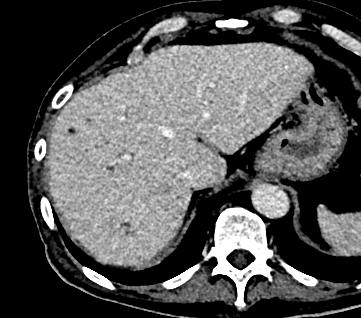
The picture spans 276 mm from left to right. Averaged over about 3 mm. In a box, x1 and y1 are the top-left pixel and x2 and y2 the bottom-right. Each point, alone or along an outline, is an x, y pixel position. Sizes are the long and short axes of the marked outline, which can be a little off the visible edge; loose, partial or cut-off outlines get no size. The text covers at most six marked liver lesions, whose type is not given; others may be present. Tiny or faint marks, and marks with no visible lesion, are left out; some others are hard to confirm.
Abdominal CT with intravenous contrast, portal venous phase, transverse slice, narrow liver window (level 80, width 150 HU).
Findings: There is a hypoattenuating focal lesion in the right lobe, measuring about 6 mm. It is too small to characterize. Position: x1=68 y1=128 x2=75 y2=133.
Summary: Hypoattenuating focal lesion in the right lobe, 6 mm on this slice.